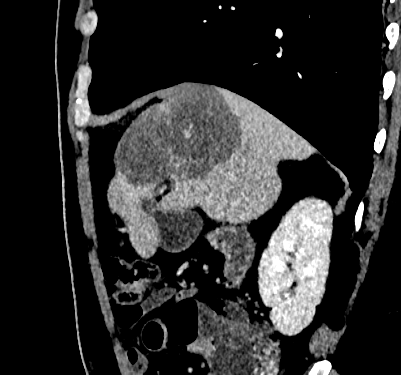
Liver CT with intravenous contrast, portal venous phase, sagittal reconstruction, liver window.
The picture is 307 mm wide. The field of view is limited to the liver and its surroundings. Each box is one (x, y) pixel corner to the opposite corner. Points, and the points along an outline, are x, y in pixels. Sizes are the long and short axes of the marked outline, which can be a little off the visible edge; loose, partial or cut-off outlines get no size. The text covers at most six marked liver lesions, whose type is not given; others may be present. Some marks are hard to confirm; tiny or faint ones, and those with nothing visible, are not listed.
FINDINGS: This plane shows a hypoattenuating, poorly enhancing lesion mostly in the right hepatic lobe, abutting the liver capsule, about 99 by 69 mm. Its attenuation is about 45 HU; the adjacent liver is about 95 HU. Location on the image: (116, 85) to (240, 184).
Impression: Hypoattenuating, poorly enhancing lesion mostly in the right hepatic lobe, 9.9 cm on this plane.